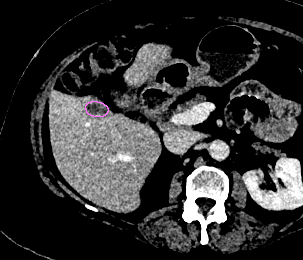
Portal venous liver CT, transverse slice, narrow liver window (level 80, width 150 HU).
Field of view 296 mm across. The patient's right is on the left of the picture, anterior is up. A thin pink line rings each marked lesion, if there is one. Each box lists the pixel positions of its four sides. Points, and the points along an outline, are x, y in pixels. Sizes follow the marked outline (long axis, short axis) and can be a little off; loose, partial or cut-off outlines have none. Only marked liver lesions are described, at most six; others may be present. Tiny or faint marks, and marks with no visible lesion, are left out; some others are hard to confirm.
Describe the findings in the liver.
This slice shows a hypoattenuating, poorly enhancing focal lesion in the right hepatic lobe, about 2.1 x 1.3 cm.
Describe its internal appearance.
Its attenuation is about 50 HU; the adjacent liver is about 95 HU.